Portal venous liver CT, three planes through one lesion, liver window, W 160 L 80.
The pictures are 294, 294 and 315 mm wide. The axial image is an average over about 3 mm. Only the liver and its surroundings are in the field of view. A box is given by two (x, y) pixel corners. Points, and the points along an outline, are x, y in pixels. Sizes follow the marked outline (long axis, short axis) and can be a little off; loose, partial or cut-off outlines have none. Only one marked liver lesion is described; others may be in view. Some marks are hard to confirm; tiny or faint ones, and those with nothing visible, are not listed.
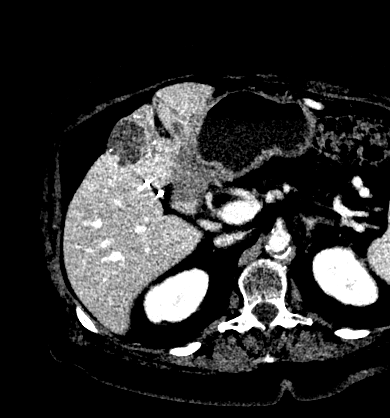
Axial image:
A hypoattenuating, poorly enhancing mass is seen in the right lobe, toward the front, subcapsular; it measures about 36 by 29 mm on this slice. It measures about 50 HU against about 120 HU in the liver around it. It is well circumscribed. Its edge follows (126, 119) (134, 121) (144, 129) (147, 135) (147, 145) (140, 157) (135, 162) (120, 165) (118, 163) (118, 158) (110, 151) (109, 139) (114, 127) (120, 121).
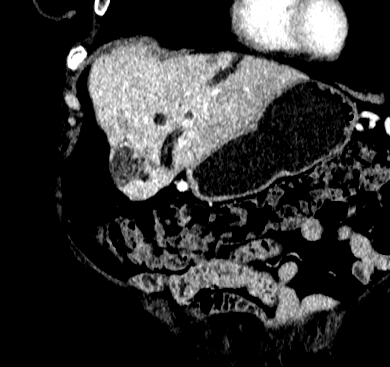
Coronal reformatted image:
34 by 30 mm. Its outline runs through (119, 146) (131, 146) (143, 155) (147, 164) (147, 170) (149, 175) (145, 181) (141, 181) (140, 179) (138, 179) (137, 181) (127, 183) (123, 186) (118, 185) (114, 181) (110, 171) (110, 162) (114, 150).
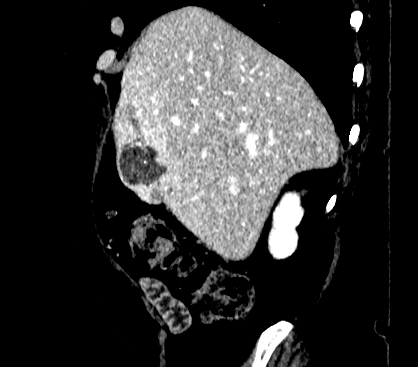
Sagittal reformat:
36 by 33 mm. Its outline runs through (126, 145) (152, 147) (156, 151) (160, 163) (165, 167) (164, 173) (147, 185) (130, 185) (129, 183) (125, 182) (119, 166) (119, 160) (122, 151).
Impression: The lesion spans 31 mm transverse, 36 mm anteroposterior and 32 mm craniocaudal, volume about 16 mL.